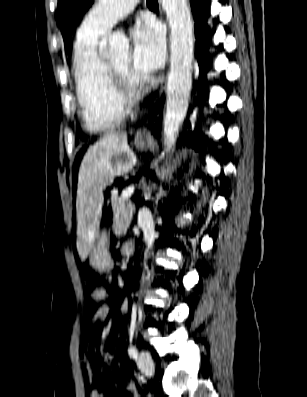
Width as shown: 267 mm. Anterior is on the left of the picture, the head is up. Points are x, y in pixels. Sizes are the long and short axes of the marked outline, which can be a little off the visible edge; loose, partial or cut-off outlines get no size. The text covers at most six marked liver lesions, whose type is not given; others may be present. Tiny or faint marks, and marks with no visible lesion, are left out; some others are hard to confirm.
Portal venous CT of the liver, sagittal reformat, liver window.
- Findings: Two focal liver lesions are marked on this plane. (1) Hypoattenuating focal lesion, in the liver, at (119, 160). (2) 10 x 5 mm hyperattenuating lesion in the left lobe, at (92, 233).
- Appearance: Lesion 1's attenuation is about 85 HU; the adjacent liver is about 115 HU.
- Impression: Two liver lesions on this plane.